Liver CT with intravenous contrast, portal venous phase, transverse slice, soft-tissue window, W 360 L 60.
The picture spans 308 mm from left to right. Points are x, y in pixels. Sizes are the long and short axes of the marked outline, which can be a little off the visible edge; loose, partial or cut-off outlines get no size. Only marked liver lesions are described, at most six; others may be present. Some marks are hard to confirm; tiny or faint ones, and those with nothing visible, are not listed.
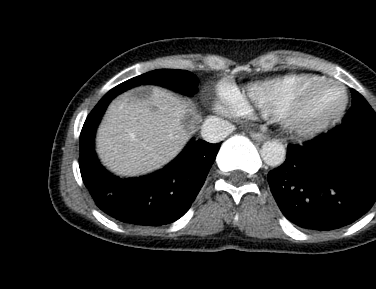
This slice shows three marked areas, which belong to two liver lesions. (1) Poorly enhancing, hypoattenuating lesion, 1.7 x 1.4 cm, in the liver, at (189, 122). (2a) Hypoattenuating part in the right lobe, anteriorly, subcapsular, at (143, 94). (2b) Hypoattenuating part, 0.7 x 0.5 cm, in the right hepatic lobe, toward the front, at (153, 108). Lesion 1 is hypoattenuating to the liver parenchyma by about 55 HU (60 versus 115 HU).